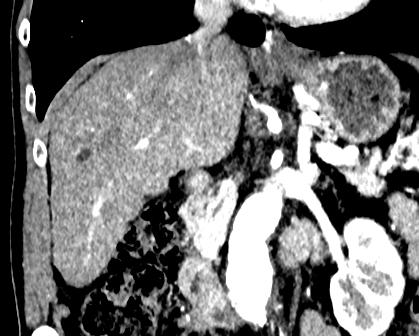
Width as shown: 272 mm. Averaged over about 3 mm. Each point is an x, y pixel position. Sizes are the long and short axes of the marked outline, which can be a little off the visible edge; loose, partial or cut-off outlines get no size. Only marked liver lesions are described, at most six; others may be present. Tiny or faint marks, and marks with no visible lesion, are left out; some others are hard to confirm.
CT of the upper abdomen, coronal reformatted image, narrow liver window (level 40, width 160 HU).
{"findings": "An oval hypoattenuating lesion is seen in the right lobe; it measures about 10 x 6 mm on this plane.", "position": "(85, 153).", "impression": "Oval hypoattenuating lesion in the right lobe, up to 1.0 cm here."}